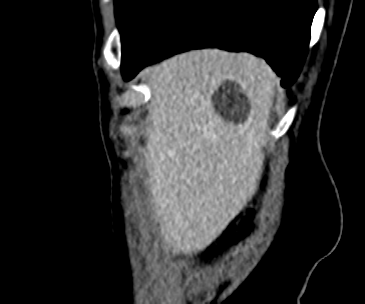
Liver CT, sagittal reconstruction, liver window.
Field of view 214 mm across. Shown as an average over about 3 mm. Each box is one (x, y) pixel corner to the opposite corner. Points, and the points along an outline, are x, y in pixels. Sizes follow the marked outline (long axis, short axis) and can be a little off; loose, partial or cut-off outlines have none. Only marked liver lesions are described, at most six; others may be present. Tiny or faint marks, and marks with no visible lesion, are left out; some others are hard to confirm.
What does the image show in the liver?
Ovoid hypoattenuating lesion in the right lobe, about 2.7 x 2.0 cm.
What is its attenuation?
It is hypoattenuating to the liver parenchyma by about 60 HU (50 versus 110 HU). It is well circumscribed.
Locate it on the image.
It lies within (212, 80) to (249, 124).